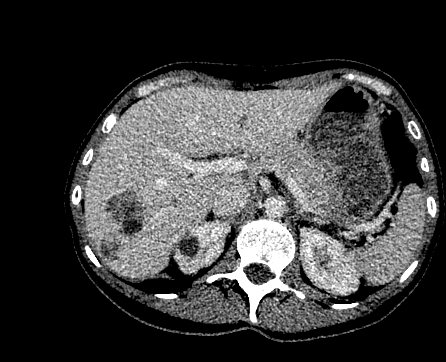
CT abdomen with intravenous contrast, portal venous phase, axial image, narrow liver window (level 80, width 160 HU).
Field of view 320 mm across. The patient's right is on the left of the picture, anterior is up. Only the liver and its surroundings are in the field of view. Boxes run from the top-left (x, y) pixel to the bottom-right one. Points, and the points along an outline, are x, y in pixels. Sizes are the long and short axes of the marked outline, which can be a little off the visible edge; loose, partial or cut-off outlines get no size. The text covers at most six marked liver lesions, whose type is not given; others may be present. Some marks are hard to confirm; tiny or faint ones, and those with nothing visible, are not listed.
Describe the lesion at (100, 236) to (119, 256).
Hypoattenuating, poorly enhancing lesion in the right liver lobe, toward the back, about 1.6 x 1.3 cm. It is hypoattenuating to the liver parenchyma by about 35 HU (60 versus 95 HU).
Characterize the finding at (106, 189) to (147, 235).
Hypoattenuating, poorly enhancing lesion in the right lobe, about 3.4 x 3.0 cm. It measures about 55 HU against about 100 HU in the liver around it.